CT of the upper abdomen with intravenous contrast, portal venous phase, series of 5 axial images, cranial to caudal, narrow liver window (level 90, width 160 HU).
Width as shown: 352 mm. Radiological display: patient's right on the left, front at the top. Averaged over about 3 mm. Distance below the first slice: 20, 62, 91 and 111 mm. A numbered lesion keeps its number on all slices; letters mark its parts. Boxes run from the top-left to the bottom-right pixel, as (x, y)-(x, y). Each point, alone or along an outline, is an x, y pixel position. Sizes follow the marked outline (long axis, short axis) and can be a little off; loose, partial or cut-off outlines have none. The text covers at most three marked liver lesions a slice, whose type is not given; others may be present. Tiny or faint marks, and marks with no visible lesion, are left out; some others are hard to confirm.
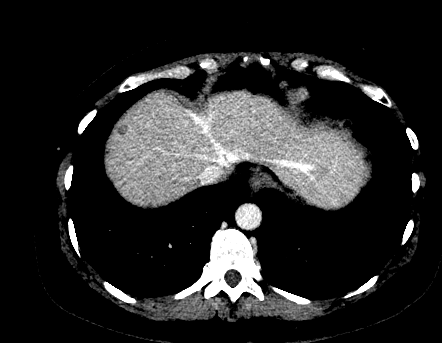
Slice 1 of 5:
(1) A hypoattenuating lesion is seen in the right lobe, anteriorly; it measures about 8 mm on this slice. It is too small to characterize. It lies within (117, 126)-(126, 134).
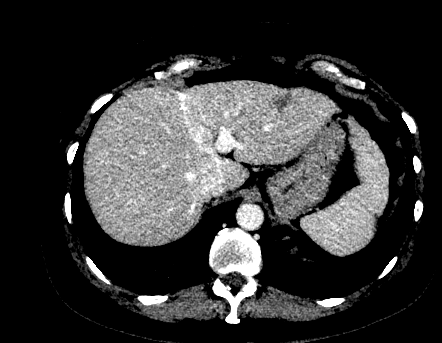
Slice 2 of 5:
(2) There is an ovoid hypoattenuating lesion in the left lobe, measuring about 14 x 10 mm. Its attenuation is about 65 HU; the adjacent liver is about 110 HU. Position: (274, 94)-(289, 108).
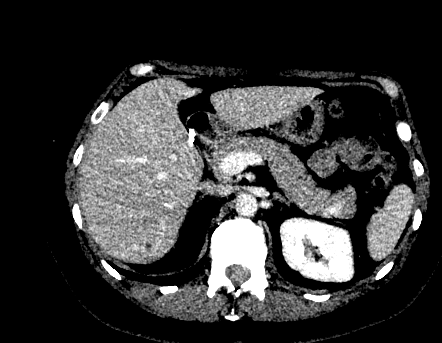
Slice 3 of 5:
(3) Hypoattenuating focal lesion in the right hepatic lobe, toward the back, about 6 x 4 mm. It is too small to characterize. It lies within (146, 243)-(150, 249).
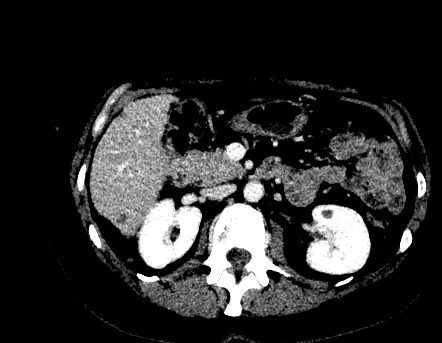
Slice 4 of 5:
(4) This slice shows a hypoattenuating focal lesion in the right hepatic lobe, posteriorly, about 9 x 7 mm. It is too small to characterize. Its bounding box is (117, 214)-(127, 223).
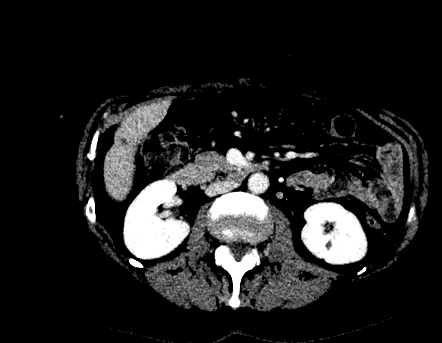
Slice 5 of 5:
(5) There is a hypoattenuating lesion in the right hepatic lobe, measuring about 7 x 5 mm. It is too small to characterize. Location on the image: (120, 138)-(126, 144).
Impression: Five liver lesions are marked in the scan in both lobes. The largest spans 14 mm transverse, 13 mm anteroposterior and 13 mm craniocaudal, volume about 0.92 mL.